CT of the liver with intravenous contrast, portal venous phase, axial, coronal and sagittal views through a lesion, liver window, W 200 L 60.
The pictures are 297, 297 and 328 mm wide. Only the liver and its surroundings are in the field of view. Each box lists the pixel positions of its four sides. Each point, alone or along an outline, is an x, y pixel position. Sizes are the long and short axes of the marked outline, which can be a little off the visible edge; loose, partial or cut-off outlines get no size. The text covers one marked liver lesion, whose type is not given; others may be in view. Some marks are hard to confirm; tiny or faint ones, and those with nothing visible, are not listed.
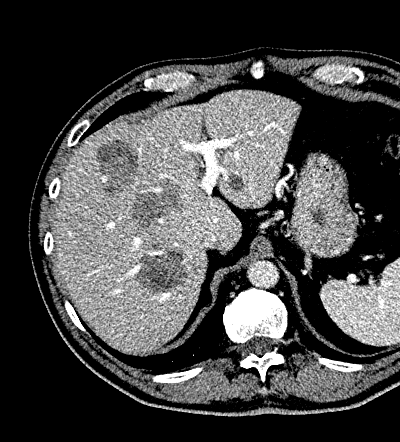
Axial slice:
This slice shows an ovoid poorly enhancing, hypoattenuating lesion in the right lobe, about 41 by 31 mm. It measures about 50 HU against about 85 HU in the liver around it. Its outline runs through (114, 140) (121, 141) (131, 148) (137, 156) (138, 166) (132, 183) (118, 193) (112, 195) (104, 189) (104, 179) (100, 172) (96, 153) (99, 147).
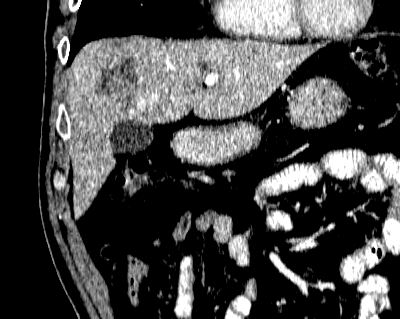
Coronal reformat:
37 by 31 mm. Its edge follows (120, 57) (130, 57) (131, 59) (133, 59) (135, 72) (138, 77) (132, 100) (130, 104) (127, 104) (126, 106) (122, 106) (121, 104) (118, 104) (113, 100) (109, 100) (104, 96) (99, 96) (96, 92) (97, 81) (103, 69) (114, 63).
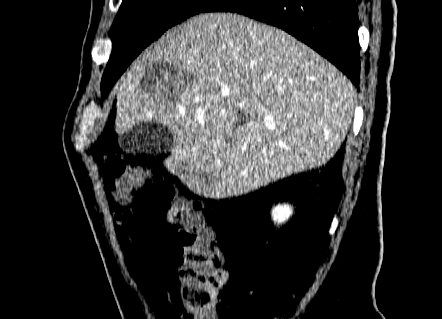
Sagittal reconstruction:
40 by 34 mm. Its edge follows (156, 59) (164, 59) (172, 65) (179, 67) (180, 69) (191, 71) (193, 75) (193, 82) (188, 92) (182, 94) (176, 102) (170, 102) (169, 104) (156, 104) (141, 88) (140, 81) (143, 76) (144, 67) (148, 63) (151, 63).
IMPRESSION: The lesion is 3.3 x 4.2 x 3.8 cm in extent (transverse x anteroposterior x craniocaudal), about 20 mL.